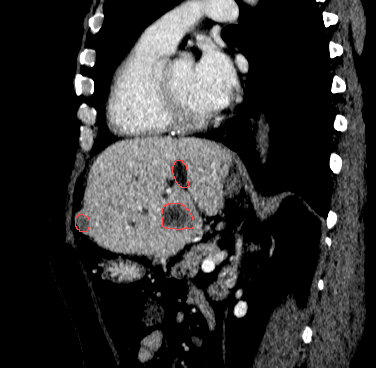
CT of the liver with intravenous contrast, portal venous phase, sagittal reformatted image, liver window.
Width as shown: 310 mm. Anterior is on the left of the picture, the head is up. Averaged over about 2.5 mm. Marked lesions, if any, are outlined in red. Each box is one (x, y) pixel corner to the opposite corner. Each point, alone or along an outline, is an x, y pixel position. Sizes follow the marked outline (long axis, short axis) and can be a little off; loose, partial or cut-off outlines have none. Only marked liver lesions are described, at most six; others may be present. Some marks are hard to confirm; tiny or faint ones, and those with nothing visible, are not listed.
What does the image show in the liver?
Three focal liver lesions are marked on this plane. (1) 28 by 23 mm poorly enhancing, hypoattenuating lesion in the left hepatic lobe, at (176, 216). (2) Hypoattenuating lesion, 22 by 11 mm, in the left liver lobe, at (179, 169). (3) Hypoattenuating lesion, 14 by 11 mm, in the left liver lobe, subcapsular, at (82, 222).
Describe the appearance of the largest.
Lesion 1 measures about 55 HU against about 115 HU in the liver around it.